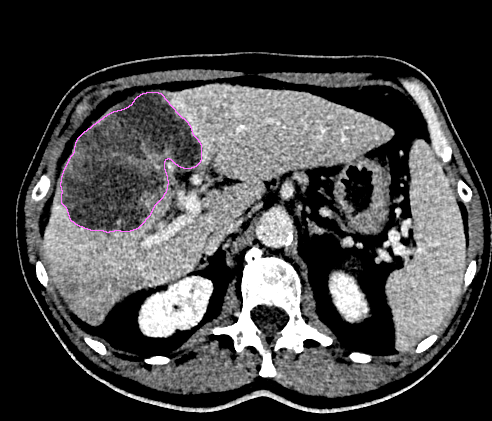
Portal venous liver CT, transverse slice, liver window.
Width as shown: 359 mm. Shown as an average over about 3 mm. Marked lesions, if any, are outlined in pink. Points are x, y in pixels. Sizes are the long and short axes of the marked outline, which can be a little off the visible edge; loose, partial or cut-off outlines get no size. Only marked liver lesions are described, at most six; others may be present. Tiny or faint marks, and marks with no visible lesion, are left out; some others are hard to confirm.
Description: This slice shows a hypoattenuating, poorly enhancing mass mainly in the right lobe, about 113 by 74 mm. Its attenuation is about 35 HU; the adjacent liver is about 90 HU.
Impression: Hypoattenuating, poorly enhancing mass mainly in the right lobe, 11.3 cm on this slice.